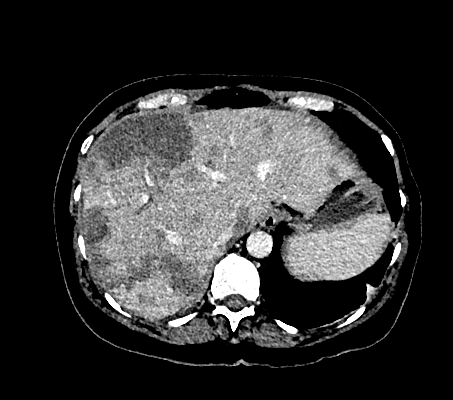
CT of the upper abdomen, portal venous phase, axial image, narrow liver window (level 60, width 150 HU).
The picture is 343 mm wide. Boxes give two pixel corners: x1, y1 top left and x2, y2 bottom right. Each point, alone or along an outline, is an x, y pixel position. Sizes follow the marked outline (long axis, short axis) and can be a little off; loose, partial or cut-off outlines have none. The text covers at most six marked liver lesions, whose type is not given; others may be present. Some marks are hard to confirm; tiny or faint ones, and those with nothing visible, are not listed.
There are at least five marked areas on this slice; they are parts of at least two liver lesions. (1a) 78 by 51 mm poorly enhancing, hypoattenuating part in the liver, within x1=92 y1=111 x2=193 y2=178. (1b) Hypoattenuating part, 65 by 25 mm overall, mainly in the right lobe, outline 155,249 161,249 172,254 180,260 201,280 203,285 201,291 195,296 187,296 180,291 174,289 170,285 168,280 161,275 153,275 143,280 137,280 129,286 126,286 117,281 125,274 129,265. (1c) Oval hypoattenuating, poorly enhancing part, 30 by 21 mm, in the right lobe, within x1=83 y1=207 x2=109 y2=245. (2) 19 by 13 mm hypoattenuating focal lesion in the liver, within x1=235 y1=207 x2=251 y2=231. (1d) Oval hypoattenuating part, 17 by 12 mm, in the right lobe, posteriorly, within x1=90 y1=251 x2=110 y2=268. Part 1a measures about 40 HU against about 75 HU in the liver around it.